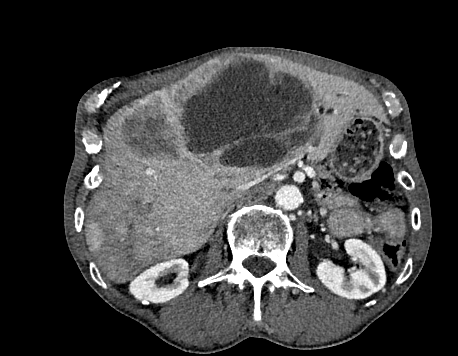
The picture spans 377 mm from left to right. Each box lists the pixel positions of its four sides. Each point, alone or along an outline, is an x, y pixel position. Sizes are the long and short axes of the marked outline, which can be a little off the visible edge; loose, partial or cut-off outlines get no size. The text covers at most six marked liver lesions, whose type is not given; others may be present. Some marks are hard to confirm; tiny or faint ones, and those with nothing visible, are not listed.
Abdominal CT with intravenous contrast, portal venous phase, axial image, liver window, W 200 L 80.
One marked liver lesion appears as two separate parts on this slice. (1a) Hypoattenuating part, 11.4 x 9.2 cm, mainly in the left lobe, within left=181, top=57, right=318, bottom=166. (1b) 5.4 x 4.5 cm hypoattenuating, poorly enhancing part mostly in the right hepatic lobe, within left=122, top=99, right=177, bottom=158. Part 1a's attenuation is about 30 HU; the adjacent liver is about 95 HU.